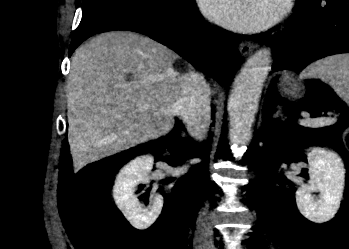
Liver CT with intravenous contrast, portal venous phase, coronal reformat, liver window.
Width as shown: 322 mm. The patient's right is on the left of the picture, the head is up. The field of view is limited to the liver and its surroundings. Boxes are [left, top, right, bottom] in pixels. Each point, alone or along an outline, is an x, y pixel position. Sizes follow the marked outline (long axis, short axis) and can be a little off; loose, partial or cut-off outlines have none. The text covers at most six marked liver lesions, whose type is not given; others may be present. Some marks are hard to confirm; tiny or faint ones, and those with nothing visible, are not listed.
Two focal liver lesions are marked on this plane. (1) Hypoattenuating lesion, 1.8 x 1.4 cm, in the right lobe, abutting the liver capsule, within [172, 58, 190, 74]. (2) Hypoattenuating lesion, 0.9 cm, in the right liver lobe, within [125, 73, 132, 81]. Lesion 1's attenuation is about 25 HU; the adjacent liver is about 105 HU. It is well defined.